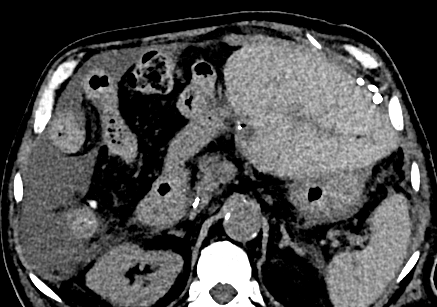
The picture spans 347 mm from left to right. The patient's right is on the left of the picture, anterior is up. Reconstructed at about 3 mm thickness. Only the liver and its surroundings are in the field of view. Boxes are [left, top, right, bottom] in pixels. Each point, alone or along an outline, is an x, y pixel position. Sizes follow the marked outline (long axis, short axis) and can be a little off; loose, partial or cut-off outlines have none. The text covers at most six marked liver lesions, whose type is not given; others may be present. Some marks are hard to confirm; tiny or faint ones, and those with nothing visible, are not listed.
CT of the upper abdomen, axial slice, narrow liver window (level 40, width 160 HU).
- Findings: This slice shows an ovoid lesion in the left liver lobe, about 1.1 x 0.7 cm.
- Position: [244, 127, 253, 138].
- Impression: Ovoid lesion, 1.1 cm, in the left liver lobe.